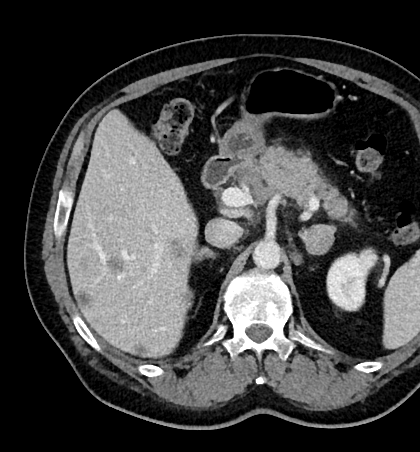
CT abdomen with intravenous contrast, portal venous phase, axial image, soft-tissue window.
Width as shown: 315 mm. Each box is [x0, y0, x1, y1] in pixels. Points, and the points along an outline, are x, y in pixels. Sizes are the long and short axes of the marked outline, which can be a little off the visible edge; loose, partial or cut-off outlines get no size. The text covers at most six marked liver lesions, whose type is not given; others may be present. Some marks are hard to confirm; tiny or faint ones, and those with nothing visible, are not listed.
This slice shows at least five marked liver lesions. (1) Ovoid hypoattenuating lesion, 16 x 12 mm, in the right hepatic lobe, outline 174,239 178,240 185,248 187,252 185,257 177,258 170,253 168,246 169,243. (2) 14 x 12 mm hypoattenuating lesion in the right hepatic lobe, outline 111,257 119,257 123,260 124,266 121,271 114,271 108,266 107,261. (3) Rounded hypoattenuating, poorly enhancing focal lesion, 13 x 11 mm, in the right liver lobe, posteriorly, outline 79,292 88,293 91,296 92,301 89,305 83,306 78,302 77,296. (4) 10 x 8 mm poorly enhancing, hypoattenuating focal lesion in the right liver lobe, posteriorly, subcapsular, outline 138,344 141,344 145,347 145,352 140,354 135,351 134,347. (5) Hypoattenuating lesion, 6 mm, in the right lobe, toward the back, abutting the liver capsule, within [184, 295, 190, 302]. Lesion 1 is hypoattenuating to the liver parenchyma by about 40 HU (80 versus 120 HU).